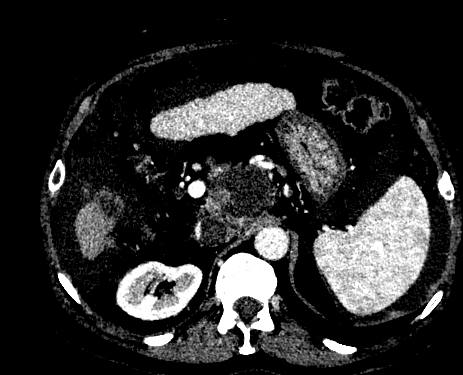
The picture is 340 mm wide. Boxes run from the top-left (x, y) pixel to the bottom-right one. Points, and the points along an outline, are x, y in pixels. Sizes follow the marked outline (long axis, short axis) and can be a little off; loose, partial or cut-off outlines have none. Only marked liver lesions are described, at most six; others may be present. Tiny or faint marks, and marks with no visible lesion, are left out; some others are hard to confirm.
CT of the liver, portal venous phase, axial slice, liver window, W 150 L 90.
Findings: This slice shows a poorly enhancing, hypoattenuating focal lesion in the right hepatic lobe. It is hypoattenuating to the liver parenchyma by about 75 HU (35 versus 110 HU). Location on the image: (108, 206).
IMPRESSION: Poorly enhancing, hypoattenuating focal lesion in the right hepatic lobe.